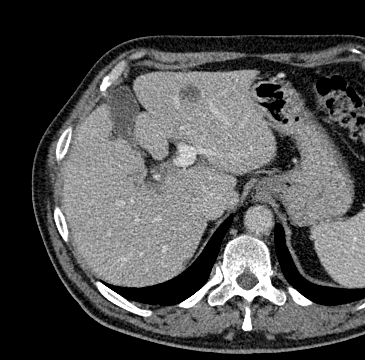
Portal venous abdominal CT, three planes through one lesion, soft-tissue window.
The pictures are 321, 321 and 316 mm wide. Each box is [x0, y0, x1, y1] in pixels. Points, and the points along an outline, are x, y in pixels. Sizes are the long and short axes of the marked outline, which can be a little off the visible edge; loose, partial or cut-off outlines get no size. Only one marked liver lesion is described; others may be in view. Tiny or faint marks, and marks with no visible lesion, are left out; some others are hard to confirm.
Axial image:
A round hypoattenuating, poorly enhancing focal lesion is seen in the left lobe; it measures about 19 by 17 mm on this slice. Its attenuation is about 35 HU; the adjacent liver is about 100 HU. Its edge follows 188,84 192,84 199,89 200,95 196,101 187,102 184,101 180,97 179,94 180,90 185,85.
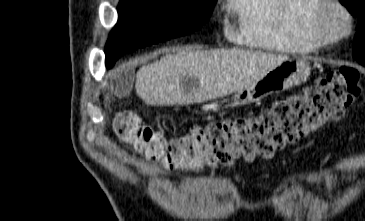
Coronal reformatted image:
20 by 19 mm. Its edge follows 185,74 196,75 200,83 198,90 194,94 191,94 190,96 188,94 183,94 179,84 181,77.
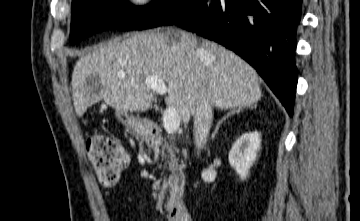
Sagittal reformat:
20 by 17 mm. Outline: 90,74 99,75 102,83 102,88 99,94 96,94 95,96 93,94 89,94 88,92 86,92 84,88 85,79 87,75.
Summary: The lesion has a longest axial diameter of 19 mm over all slices, spans 20 mm from top to bottom and holds about 3.2 mL.